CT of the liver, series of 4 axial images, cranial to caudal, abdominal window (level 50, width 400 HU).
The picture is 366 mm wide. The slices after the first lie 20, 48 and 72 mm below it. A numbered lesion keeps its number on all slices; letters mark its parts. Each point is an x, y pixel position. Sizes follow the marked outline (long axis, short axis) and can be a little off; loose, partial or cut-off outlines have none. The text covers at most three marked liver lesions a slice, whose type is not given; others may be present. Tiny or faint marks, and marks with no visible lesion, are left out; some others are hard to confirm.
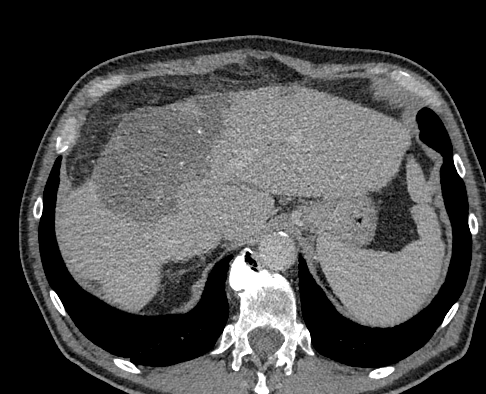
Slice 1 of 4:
Two focal liver lesions are marked on this slice. (1) Hypoattenuating lesion, 126 by 75 mm, in the liver, subcapsular, at (154, 152). (2) 13 by 9 mm oval hypoattenuating focal lesion in the left lobe, subcapsular, at (284, 92). Lesion 1 measures about 35 HU against about 75 HU in the liver around it.
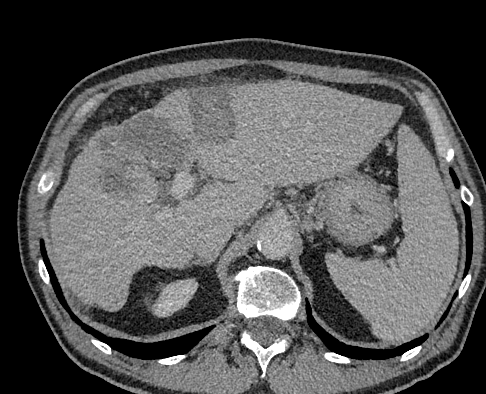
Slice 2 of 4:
This slice shows two marked areas that join into one lesion outside it. (1a) Lobulated hypoattenuating part, 76 by 52 mm overall, mainly in the right lobe, at (132, 148). (1b) Hypoattenuating part, 48 by 38 mm, mostly in the left hepatic lobe, at (213, 120). Part 1a measures about 40 HU against about 75 HU in the liver around it. Its outline is notched, as when neighboring lesions touch.
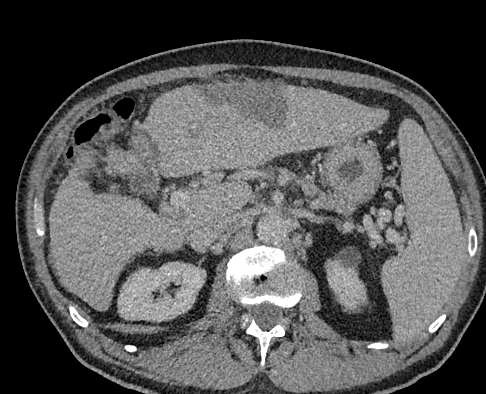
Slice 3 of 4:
(1) There is a large hypoattenuating lesion in the left liver lobe, subcapsular. This slice passes near its lower end. Its attenuation is about 40 HU; the adjacent liver is about 80 HU. It lies at (263, 101).
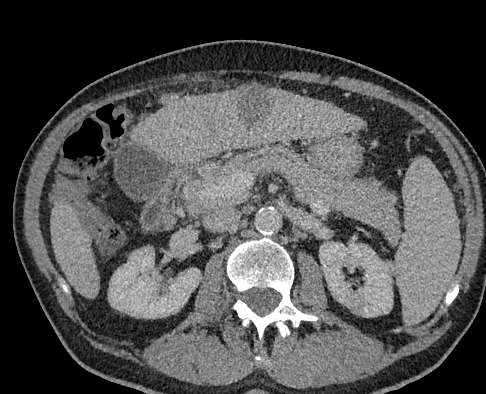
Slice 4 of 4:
(1) There is a hypoattenuating lesion in the left liver lobe, abutting the liver capsule. This slice passes near its lower end. Its attenuation is about 40 HU; the adjacent liver is about 85 HU. Position: (254, 103).
Impression: Two marked liver lesions are seen on these slices in both lobes. The largest is 14.9 x 11.7 x 13.1 cm in extent (transverse x anteroposterior x craniocaudal), about 410 mL.